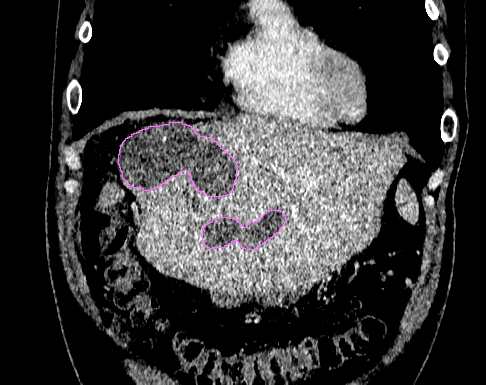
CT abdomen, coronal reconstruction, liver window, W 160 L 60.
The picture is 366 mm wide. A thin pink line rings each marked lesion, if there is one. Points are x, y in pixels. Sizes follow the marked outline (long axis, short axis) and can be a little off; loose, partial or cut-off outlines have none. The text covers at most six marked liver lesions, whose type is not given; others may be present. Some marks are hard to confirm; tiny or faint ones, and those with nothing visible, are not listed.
Description: This plane shows two marked areas that join into one lesion outside it. (1a) Lobulated hypoattenuating part in the liver, subcapsular, 90 x 50 mm overall, at (147, 159). (1b) Hypoattenuating part, 64 x 21 mm overall, in the left liver lobe, at (220, 232). Part 1a's attenuation is about 35 HU; the adjacent liver is about 75 HU. It could be a cluster of lesions or two adjacent lesions that have merged.